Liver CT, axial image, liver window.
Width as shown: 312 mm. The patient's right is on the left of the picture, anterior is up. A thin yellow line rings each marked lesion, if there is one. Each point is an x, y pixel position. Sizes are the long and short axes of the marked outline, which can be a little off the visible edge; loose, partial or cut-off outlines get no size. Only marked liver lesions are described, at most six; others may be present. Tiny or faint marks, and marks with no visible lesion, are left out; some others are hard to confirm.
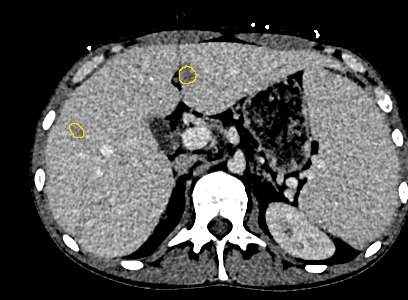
Two marked liver lesions are seen on this slice. (1) 12 x 12 mm hypoattenuating lesion in the liver, at (187, 75). (2) Oval hypoattenuating lesion, 12 x 8 mm, in the right liver lobe, at (76, 130). Lesion 1 is hypoattenuating to the liver parenchyma by about 30 HU (65 versus 95 HU).